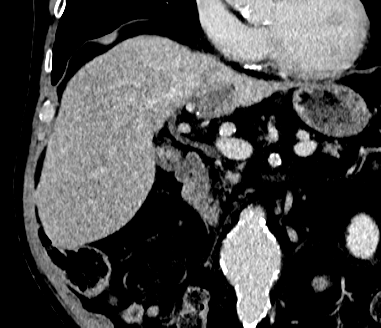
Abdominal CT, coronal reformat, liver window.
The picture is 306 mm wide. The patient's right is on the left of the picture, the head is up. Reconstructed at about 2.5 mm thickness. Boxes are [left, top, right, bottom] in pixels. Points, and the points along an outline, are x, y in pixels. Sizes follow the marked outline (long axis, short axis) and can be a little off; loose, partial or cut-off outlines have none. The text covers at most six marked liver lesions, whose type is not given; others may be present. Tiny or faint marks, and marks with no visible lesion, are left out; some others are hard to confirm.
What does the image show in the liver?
Hypoattenuating lesion in the liver, abutting the liver capsule.
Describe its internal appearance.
It measures about 50 HU against about 80 HU in the liver around it.
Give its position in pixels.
It lies at (215, 97).